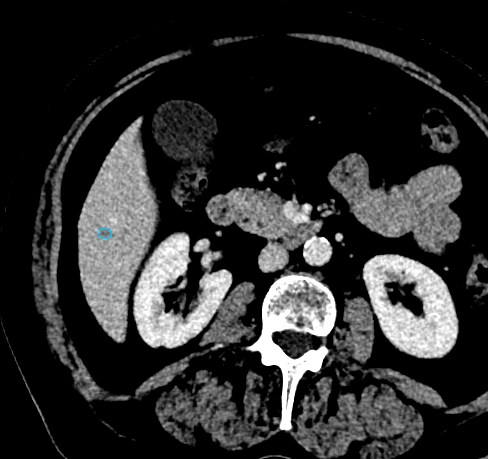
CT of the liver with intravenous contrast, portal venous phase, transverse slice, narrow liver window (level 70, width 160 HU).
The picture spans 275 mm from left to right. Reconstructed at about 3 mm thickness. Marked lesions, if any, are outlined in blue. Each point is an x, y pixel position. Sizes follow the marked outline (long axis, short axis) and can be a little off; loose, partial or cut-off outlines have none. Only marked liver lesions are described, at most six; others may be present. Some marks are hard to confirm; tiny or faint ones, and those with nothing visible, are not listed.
There is a hypoattenuating focal lesion in the right lobe, measuring about 6 mm. It is too small to characterize.